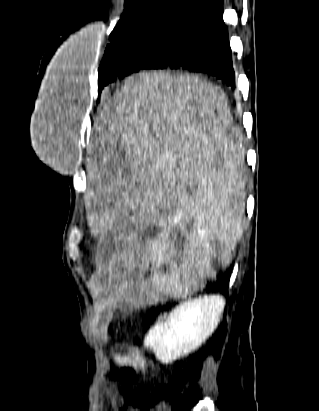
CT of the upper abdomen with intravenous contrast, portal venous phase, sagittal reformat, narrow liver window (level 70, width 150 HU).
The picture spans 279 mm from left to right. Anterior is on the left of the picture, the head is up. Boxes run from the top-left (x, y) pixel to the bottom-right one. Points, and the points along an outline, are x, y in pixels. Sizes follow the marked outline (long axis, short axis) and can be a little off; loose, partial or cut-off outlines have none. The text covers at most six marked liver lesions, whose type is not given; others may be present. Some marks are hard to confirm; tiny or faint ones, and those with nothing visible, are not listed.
FINDINGS: There are at least five marked areas on this plane; they are parts of at least two liver lesions. (1a) Large slightly hypoattenuating part, in the right liver lobe, at (116, 181). (2) Hypoattenuating focal lesion, in the right lobe, at (180, 242). (1b) Hypoattenuating part, 10 by 7 mm, in the right lobe, outline 213,257 217,257 217,260 219,261 219,266 212,266. (1c) Hypoattenuating part, in the right lobe, at (190, 225). (1d) Hypoattenuating part, in the right hepatic lobe, at (216, 245). Part 1a measures about 70 HU against about 85 HU in the liver around it. It may consist of adjoining lesions.
Conclusion: Multiple liver lesions in the right lobe. All are hypoattenuating to the liver.